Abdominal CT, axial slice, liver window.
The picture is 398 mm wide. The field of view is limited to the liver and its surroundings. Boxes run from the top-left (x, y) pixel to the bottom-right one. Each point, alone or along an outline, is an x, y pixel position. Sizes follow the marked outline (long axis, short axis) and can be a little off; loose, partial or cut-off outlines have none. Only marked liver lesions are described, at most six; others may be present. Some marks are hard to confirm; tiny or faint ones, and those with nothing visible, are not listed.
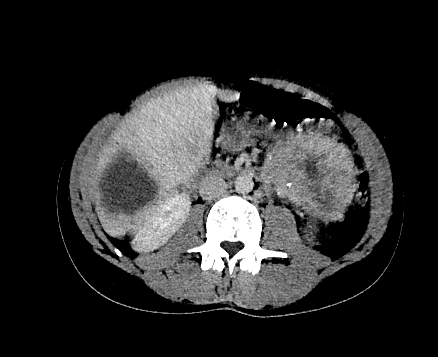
- Findings: A round hypoattenuating mass is seen in the right hepatic lobe; it measures about 61 by 56 mm on this slice.
- Appearance: It measures about 30 HU against about 75 HU in the liver around it.
- Position: Its edge follows 120,151 128,152 146,169 148,174 157,184 158,191 157,196 154,201 142,209 138,210 132,214 119,214 113,216 107,214 99,204 98,180 106,164 115,154.
- Impression: Round hypoattenuating mass, 6.1 cm, in the right hepatic lobe.